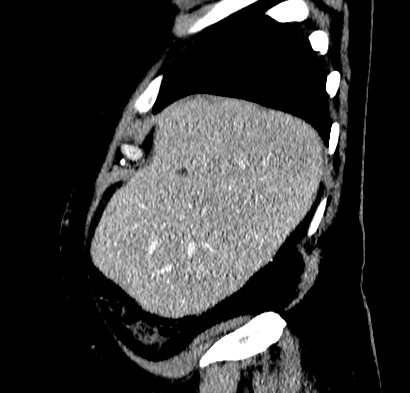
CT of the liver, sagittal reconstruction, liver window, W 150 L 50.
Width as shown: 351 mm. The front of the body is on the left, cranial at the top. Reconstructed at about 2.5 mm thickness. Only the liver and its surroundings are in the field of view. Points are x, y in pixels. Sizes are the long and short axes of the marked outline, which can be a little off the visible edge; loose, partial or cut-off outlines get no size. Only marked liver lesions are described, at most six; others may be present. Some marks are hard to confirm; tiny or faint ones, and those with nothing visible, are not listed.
FINDINGS: A rounded hypoattenuating lesion is seen in the right liver lobe; it measures about 1.0 x 0.9 cm on this plane. It is hypoattenuating to the liver parenchyma by about 40 HU (25 versus 65 HU). Position: (182, 172).
Impression: Rounded hypoattenuating lesion in the right liver lobe, up to 1.0 cm here.